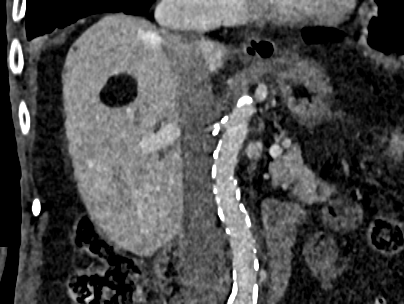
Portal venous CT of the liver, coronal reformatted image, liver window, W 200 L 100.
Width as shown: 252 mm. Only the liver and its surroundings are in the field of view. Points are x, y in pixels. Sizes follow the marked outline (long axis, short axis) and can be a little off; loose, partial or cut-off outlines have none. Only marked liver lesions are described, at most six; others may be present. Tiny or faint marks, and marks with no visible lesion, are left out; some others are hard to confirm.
This plane shows a hypoattenuating focal lesion in the right hepatic lobe, about 23 by 19 mm. It measures about 10 HU against about 110 HU in the liver around it. It is well defined.